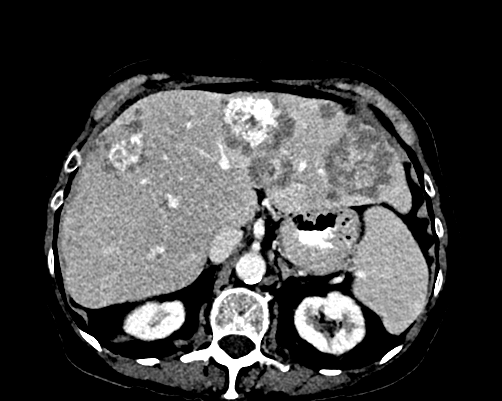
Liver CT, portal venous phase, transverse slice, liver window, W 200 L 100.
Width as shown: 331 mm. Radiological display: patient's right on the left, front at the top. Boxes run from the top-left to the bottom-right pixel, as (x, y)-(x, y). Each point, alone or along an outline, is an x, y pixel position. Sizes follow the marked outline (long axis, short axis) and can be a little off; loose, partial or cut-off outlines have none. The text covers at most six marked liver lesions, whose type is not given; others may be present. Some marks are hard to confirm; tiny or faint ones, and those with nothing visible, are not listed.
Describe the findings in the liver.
There are at least four marked areas on this slice; they are parts of at least three liver lesions. (1) Heterogeneously enhancing mass lesion, 69 by 46 mm, in the left hepatic lobe, within (224, 93)-(294, 187). (2a) Hypoattenuating part, 58 by 46 mm, in the left lobe, within (325, 117)-(393, 200). (3) Lesion with heterogeneous contrast enhancement in the liver, at (121, 151). (2b) Rounded hypoattenuating part, 13 by 12 mm, in the left hepatic lobe, subcapsular, within (319, 103)-(337, 119).